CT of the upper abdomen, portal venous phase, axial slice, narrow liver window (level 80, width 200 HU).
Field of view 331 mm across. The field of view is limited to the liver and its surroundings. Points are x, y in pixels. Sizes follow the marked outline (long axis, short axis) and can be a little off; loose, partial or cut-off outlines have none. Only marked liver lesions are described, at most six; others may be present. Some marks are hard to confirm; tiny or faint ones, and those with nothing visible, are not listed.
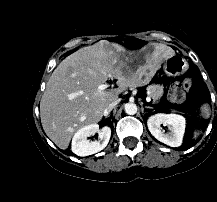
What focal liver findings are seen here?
This slice shows four marked areas, which belong to three liver lesions. (1a) Lobulated hypoattenuating, poorly enhancing part, 81 by 44 mm overall, mainly in the left lobe, abutting the liver capsule, at (127, 62). (2) Mildly hypoattenuating lesion, in the right liver lobe, toward the front, at (70, 70). It is larger on the slices above. (3) Hypoattenuating lesion, 8 by 6 mm, in the left liver lobe, at (143, 77). (1b) Hypoattenuating part, 6 mm, in the left hepatic lobe, at (147, 70). Lesion 3 is too small to characterize.
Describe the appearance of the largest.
Part 1a measures about 60 HU against about 90 HU in the liver around it. Its outline is notched, as when neighboring lesions touch.